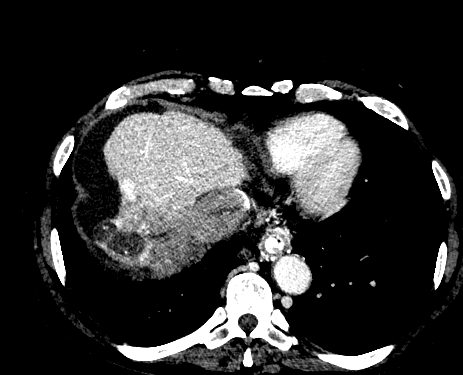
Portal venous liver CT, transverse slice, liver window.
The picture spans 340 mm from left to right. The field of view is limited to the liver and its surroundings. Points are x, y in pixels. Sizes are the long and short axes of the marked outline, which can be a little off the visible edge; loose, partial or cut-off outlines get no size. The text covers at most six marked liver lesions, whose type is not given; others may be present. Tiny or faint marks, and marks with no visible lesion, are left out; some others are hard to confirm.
Description: This slice shows a large lobulated hypoattenuating mass mostly in the right hepatic lobe. It measures about 85 HU against about 110 HU in the liver around it. It enhances unevenly, from about 40 to 110 HU. Its outline is notched, as when neighboring lesions touch. It lies at (179, 239).
Impression: Large lobulated hypoattenuating mass mostly in the right hepatic lobe on this slice.